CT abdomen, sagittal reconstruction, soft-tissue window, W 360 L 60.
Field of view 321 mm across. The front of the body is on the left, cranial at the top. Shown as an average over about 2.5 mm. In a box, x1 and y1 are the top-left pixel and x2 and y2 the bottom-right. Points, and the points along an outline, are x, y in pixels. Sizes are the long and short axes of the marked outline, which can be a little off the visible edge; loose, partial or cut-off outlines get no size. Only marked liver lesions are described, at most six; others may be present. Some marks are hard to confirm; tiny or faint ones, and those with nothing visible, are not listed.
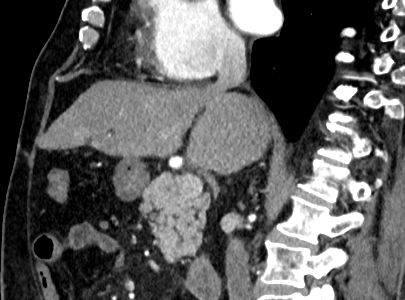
Description: Oval hyperattenuating lesion in the left hepatic lobe, about 19 by 10 mm. Its attenuation is about 95 HU; the adjacent liver is about 70 HU. Its outline runs through 78,127 93,127 93,133 88,138 72,138 73,131.
IMPRESSION: Oval hyperattenuating lesion in the left hepatic lobe, 1.9 cm on this plane.